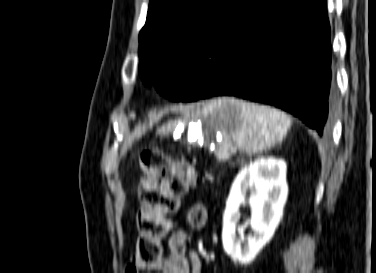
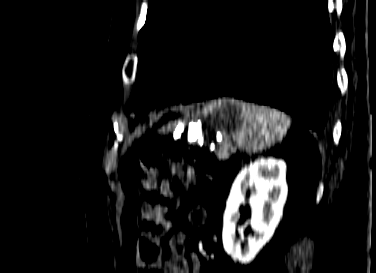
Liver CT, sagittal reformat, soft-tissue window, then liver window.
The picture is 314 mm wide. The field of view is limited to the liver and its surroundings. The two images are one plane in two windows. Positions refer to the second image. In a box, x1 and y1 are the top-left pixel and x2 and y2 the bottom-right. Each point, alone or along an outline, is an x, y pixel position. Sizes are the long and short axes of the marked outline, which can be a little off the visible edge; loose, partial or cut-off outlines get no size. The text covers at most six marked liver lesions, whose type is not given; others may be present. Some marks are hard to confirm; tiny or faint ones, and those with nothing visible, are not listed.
This plane shows a hypoattenuating focal lesion in the liver, about 2.9 x 2.5 cm. It measures about 60 HU against about 130 HU in the liver around it. Outline: 221,102 235,102 236,105 239,105 240,108 239,122 236,131 234,131 233,134 221,134 221,132 218,131 214,123 212,122 211,114 213,108 216,108 217,105 221,104.